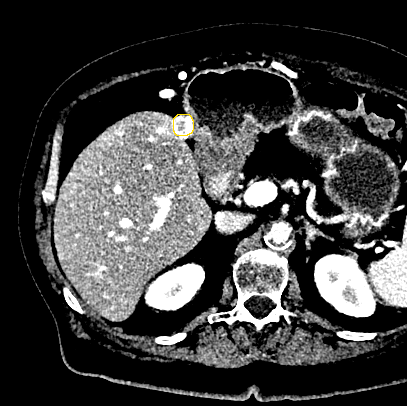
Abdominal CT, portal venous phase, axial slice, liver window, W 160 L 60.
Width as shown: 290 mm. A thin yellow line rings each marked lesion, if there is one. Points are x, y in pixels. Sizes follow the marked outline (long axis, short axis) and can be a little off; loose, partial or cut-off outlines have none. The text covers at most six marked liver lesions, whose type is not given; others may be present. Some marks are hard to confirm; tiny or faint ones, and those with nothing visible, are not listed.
FINDINGS: A round hyperattenuating lesion is seen in the liver, abutting the liver capsule; it measures about 1.6 x 1.5 cm on this slice. It is hyperattenuating to the liver parenchyma by about 55 HU (140 versus 85 HU). A markedly hyperattenuating focus of over 300 HU lies within it.
Impression: Round hyperattenuating lesion in the liver, up to 1.6 cm here.